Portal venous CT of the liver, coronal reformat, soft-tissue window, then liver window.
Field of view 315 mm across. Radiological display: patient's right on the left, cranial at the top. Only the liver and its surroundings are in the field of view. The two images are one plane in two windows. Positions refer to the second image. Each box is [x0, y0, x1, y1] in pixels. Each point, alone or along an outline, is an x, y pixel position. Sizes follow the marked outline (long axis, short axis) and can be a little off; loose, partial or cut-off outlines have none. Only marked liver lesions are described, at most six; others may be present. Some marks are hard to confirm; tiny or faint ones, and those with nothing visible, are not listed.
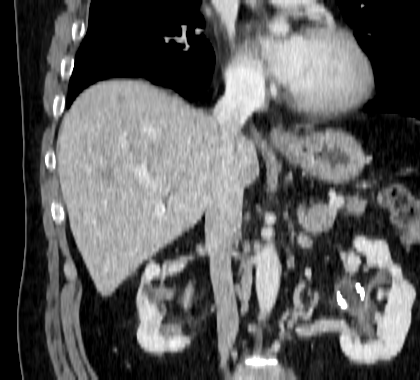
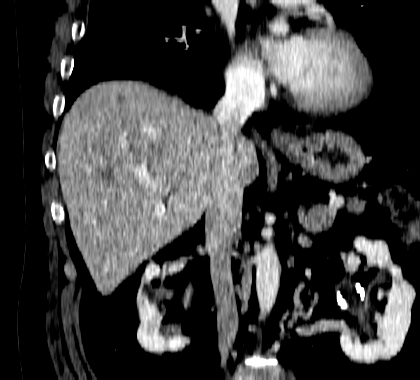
This plane shows a hypoattenuating focal lesion in the right hepatic lobe, about 1.4 x 1.3 cm. It measures about 75 HU against about 110 HU in the liver around it. Location on the image: [98, 164, 114, 179].